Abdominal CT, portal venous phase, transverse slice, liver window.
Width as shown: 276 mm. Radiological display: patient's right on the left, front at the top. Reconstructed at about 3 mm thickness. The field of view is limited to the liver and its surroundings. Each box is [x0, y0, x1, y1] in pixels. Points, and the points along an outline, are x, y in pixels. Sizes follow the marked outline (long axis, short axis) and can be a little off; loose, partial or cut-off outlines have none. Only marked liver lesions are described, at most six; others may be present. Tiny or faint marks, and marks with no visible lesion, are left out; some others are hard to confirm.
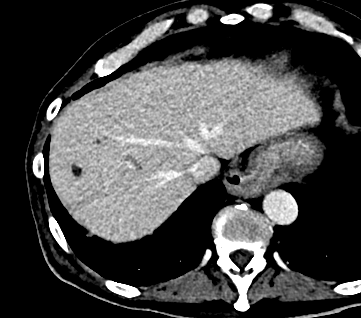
- Findings: This slice shows a hypoattenuating focal lesion in the right lobe, about 9 mm.
- Position: 74,165 80,168 81,172 79,175 73,174 72,166.
- Impression: Hypoattenuating focal lesion in the right lobe, up to 9 mm here.